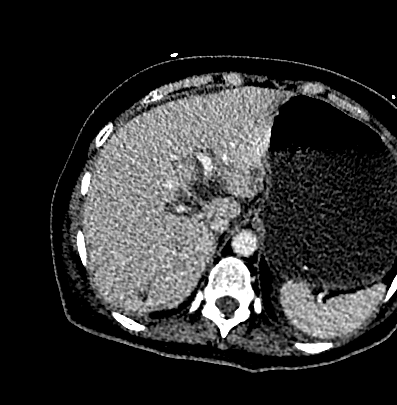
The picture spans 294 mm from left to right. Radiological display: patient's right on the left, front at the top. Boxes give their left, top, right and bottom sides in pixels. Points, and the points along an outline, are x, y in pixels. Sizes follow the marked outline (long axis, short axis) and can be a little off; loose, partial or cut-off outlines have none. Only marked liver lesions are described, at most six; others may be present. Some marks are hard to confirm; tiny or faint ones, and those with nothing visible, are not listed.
Liver CT with intravenous contrast, portal venous phase, axial slice, liver window.
Description: At least two marked liver lesions are seen on this slice. (1) Hypoattenuating focal lesion, in the liver, at (256, 174). This slice passes near its lower end. (2) Poorly enhancing, hypoattenuating lesion, in the right hepatic lobe, toward the back, at (144, 294). Lesion 1 is hypoattenuating to the liver parenchyma by about 40 HU (60 versus 100 HU).
Impression: Multiple liver lesions.